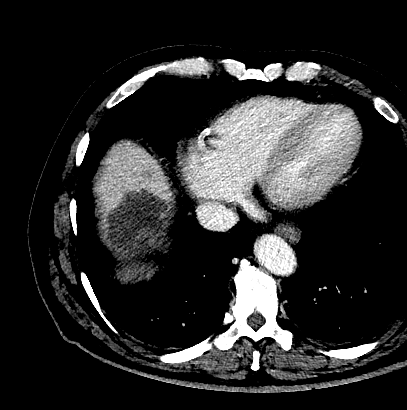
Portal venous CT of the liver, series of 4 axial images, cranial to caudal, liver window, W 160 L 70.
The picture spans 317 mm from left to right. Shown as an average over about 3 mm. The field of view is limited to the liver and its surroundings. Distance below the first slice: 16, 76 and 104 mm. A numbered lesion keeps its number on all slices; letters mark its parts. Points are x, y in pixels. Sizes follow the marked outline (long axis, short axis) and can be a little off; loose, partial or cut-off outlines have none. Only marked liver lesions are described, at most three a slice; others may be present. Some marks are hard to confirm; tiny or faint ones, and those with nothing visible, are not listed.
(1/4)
(1) Large hypoattenuating lesion in the right hepatic lobe, subcapsular. Its attenuation is about 25 HU; the adjacent liver is about 95 HU. It is heterogeneous. It lies at (142, 222).
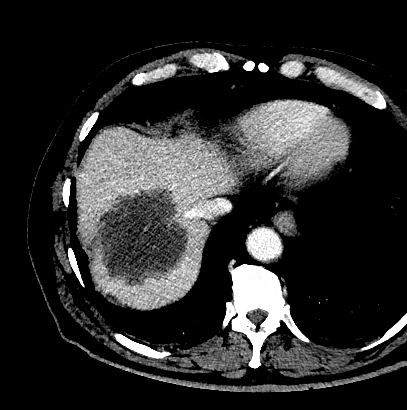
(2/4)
(1) A round hypoattenuating mass is seen in the right lobe; it measures about 80 x 70 mm on this slice. It is hypoattenuating to the liver parenchyma by about 65 HU (30 versus 95 HU).
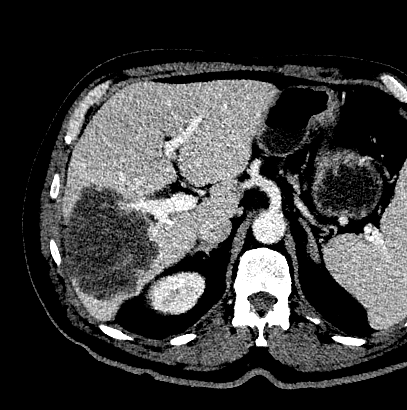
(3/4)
(1) There is a hypoattenuating mass in the right liver lobe, measuring about 90 x 74 mm. It is hypoattenuating to the liver parenchyma by about 65 HU (30 versus 95 HU).
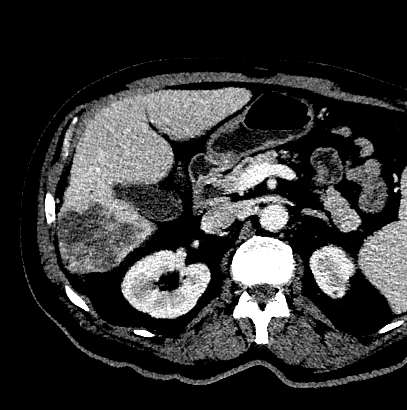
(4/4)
(1) This slice shows a hypoattenuating, poorly enhancing lesion in the right lobe, about 66 x 48 mm. It is hypoattenuating to the liver parenchyma by about 50 HU (45 versus 95 HU).
Summary: One marked liver lesion is seen on these slices in the right lobe.